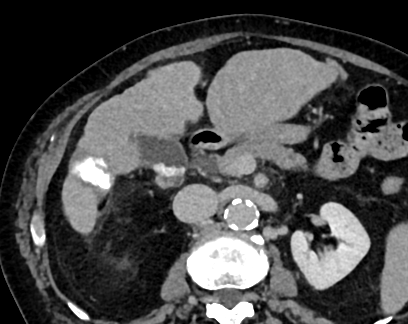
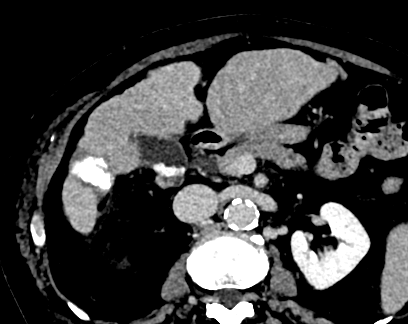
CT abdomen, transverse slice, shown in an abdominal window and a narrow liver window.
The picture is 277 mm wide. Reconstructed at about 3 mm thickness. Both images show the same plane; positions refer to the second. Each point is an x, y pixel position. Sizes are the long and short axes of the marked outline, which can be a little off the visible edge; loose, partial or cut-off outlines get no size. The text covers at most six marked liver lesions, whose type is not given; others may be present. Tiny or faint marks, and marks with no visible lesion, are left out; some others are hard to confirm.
FINDINGS: This slice shows a heterogeneous lesion in the right lobe, subcapsular, about 34 by 22 mm. A markedly hyperattenuating focus of over 500 HU lies within it.
IMPRESSION: Heterogeneous lesion in the right lobe, up to 3.4 cm here.